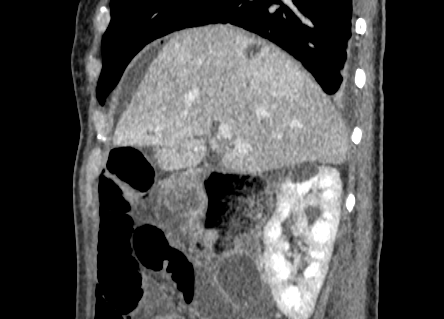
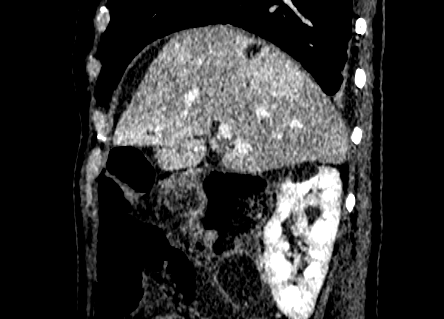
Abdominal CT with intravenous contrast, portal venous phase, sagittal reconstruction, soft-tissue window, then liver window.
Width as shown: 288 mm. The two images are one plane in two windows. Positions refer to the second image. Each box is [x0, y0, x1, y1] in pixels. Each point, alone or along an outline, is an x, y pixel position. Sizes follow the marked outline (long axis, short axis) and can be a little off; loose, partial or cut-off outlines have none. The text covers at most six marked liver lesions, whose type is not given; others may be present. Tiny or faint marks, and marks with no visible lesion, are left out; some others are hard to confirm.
{"findings": "Hypoattenuating lesion in the right hepatic lobe, about 12 x 9 mm.", "appearance": "Its attenuation is about 35 HU; the adjacent liver is about 120 HU. Its margin is well defined.", "position": "It lies within [245, 43, 260, 58].", "impression": "Hypoattenuating lesion, 1.2 cm, in the right hepatic lobe."}